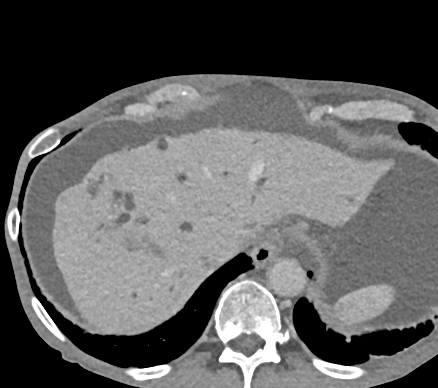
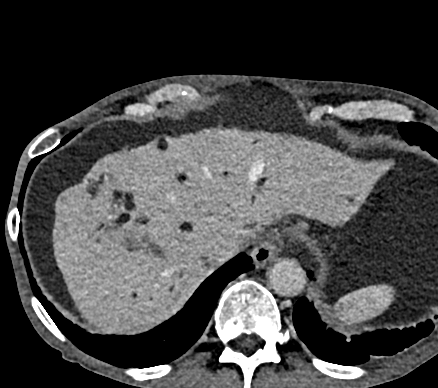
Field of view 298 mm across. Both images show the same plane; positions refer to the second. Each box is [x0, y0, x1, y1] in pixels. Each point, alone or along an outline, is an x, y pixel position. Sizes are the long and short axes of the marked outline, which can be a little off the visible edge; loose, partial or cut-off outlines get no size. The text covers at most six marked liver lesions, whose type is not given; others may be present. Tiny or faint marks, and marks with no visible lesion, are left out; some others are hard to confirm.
CT of the liver with intravenous contrast, portal venous phase, transverse slice, soft-tissue window, then liver window.
FINDINGS: This slice shows two marked liver lesions. (1) Hypoattenuating focal lesion, in the right lobe, at (143, 243). This slice passes near its lower end. (2) Hypoattenuating focal lesion in the right hepatic lobe, at (93, 188). Lesion 1 measures about 65 HU against about 95 HU in the liver around it.
Summary: Two liver lesions in the right lobe on this slice.